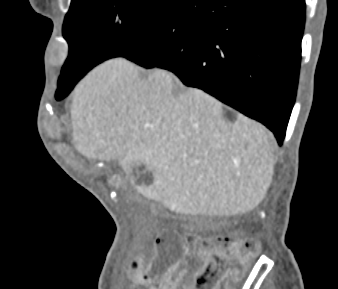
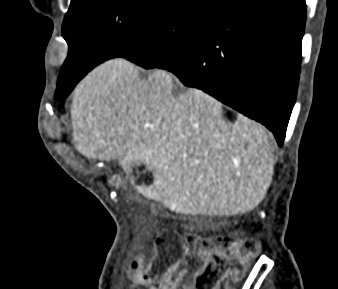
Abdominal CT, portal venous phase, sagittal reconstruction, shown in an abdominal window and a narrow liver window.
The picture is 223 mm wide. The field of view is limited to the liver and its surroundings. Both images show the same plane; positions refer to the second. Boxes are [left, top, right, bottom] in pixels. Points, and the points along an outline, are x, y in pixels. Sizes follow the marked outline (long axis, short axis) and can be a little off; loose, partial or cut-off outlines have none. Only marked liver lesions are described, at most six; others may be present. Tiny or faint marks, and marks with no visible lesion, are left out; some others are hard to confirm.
This plane shows two marked liver lesions. (1) Poorly enhancing, hypoattenuating focal lesion, 1.7 x 1.3 cm, in the right liver lobe, outline 134,164 144,164 151,171 152,181 150,184 136,184 131,173. (2) Oval hypoattenuating lesion in the right liver lobe, posteriorly, subcapsular, at (230, 115). This plane passes near its edge. Lesion 1 measures about 45 HU against about 130 HU in the liver around it. It is well defined.